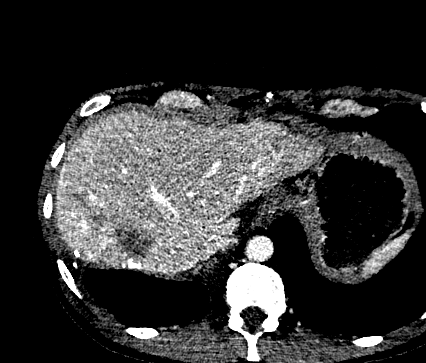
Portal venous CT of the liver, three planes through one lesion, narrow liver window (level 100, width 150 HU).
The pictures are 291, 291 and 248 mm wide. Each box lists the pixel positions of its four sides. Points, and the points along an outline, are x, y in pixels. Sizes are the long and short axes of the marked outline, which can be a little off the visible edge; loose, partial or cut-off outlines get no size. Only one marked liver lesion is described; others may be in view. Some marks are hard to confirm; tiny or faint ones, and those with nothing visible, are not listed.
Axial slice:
There is an oval hypoattenuating lesion in the right hepatic lobe, posteriorly, measuring about 2.8 x 1.9 cm. It measures about 70 HU against about 115 HU in the liver around it. It lies within left=112, top=228, right=150, bottom=261.
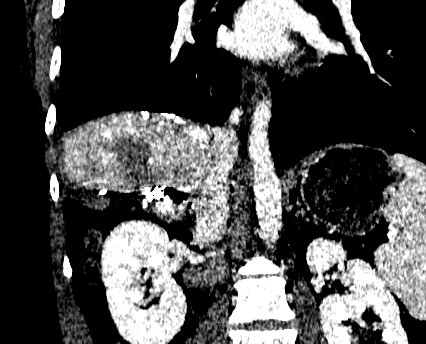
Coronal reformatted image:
3.9 x 2.5 cm. Location on the image: left=106, top=135, right=150, bottom=186.
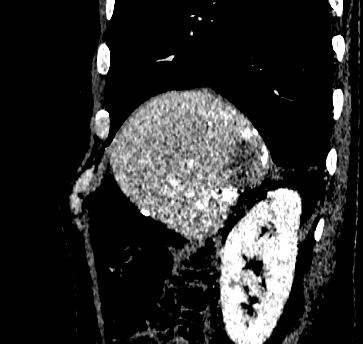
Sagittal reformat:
It lies at (246, 154).
Conclusion: Oval hypoattenuating lesion in the right hepatic lobe.